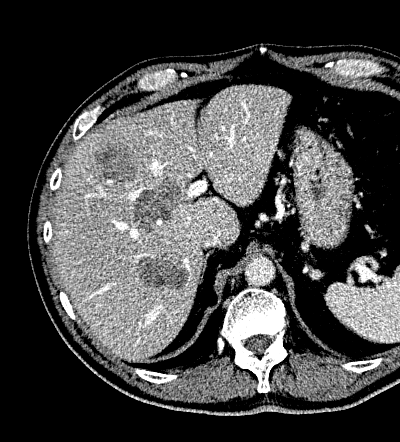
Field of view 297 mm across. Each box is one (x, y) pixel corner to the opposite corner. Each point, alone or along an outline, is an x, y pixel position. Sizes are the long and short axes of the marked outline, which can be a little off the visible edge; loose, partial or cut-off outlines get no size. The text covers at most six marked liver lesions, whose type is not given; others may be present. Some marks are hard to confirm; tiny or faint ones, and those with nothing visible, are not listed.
CT of the upper abdomen with intravenous contrast, portal venous phase, axial image, liver window, W 200 L 60.
- Findings: Three marked liver lesions are seen on this slice. (1) Poorly enhancing, hypoattenuating lesion, 4.2 x 2.9 cm, mainly in the right lobe, within (133, 179) to (180, 230). (2) Oval poorly enhancing, hypoattenuating lesion, 3.8 x 2.5 cm, in the right liver lobe, within (139, 255) to (187, 288). (3) Hypoattenuating mass lesion, 3.2 x 2.7 cm, in the right liver lobe, anteriorly, within (96, 145) to (136, 185).
- Appearance: Lesion 1 measures about 55 HU against about 90 HU in the liver around it.
- Impression: Three liver lesions in the right lobe, the largest 4.2 cm on this slice. All are hypoattenuating to the liver.